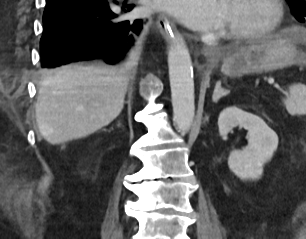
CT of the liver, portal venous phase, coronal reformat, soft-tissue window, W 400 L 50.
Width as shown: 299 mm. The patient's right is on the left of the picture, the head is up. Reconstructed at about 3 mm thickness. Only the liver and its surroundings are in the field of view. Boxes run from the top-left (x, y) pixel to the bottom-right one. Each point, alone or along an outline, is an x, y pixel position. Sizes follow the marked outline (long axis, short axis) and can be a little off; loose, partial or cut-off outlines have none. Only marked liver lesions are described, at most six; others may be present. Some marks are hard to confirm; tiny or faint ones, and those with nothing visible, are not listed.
{"findings": "Hyperattenuating focal lesion in the right liver lobe, about 15 x 9 mm.", "appearance": "Its attenuation is about 135 HU; the adjacent liver is about 100 HU.", "position": "Its bounding box is (39, 126) to (52, 134).", "impression": "Hyperattenuating focal lesion, 1.5 cm, in the right liver lobe."}